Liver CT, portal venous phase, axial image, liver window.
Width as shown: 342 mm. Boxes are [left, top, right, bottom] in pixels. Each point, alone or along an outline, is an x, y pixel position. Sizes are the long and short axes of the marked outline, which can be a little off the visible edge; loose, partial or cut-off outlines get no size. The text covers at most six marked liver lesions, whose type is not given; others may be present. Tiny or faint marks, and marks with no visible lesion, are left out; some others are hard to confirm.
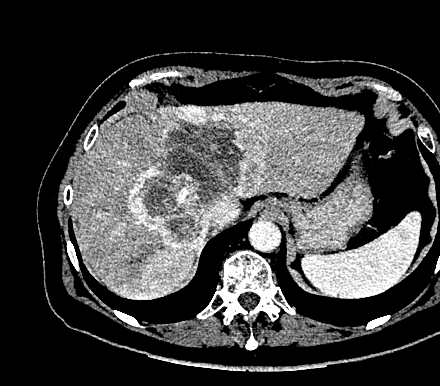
On this image: Lobulated lesion with heterogeneous contrast enhancement in the liver, about 110 x 82 mm overall. It enhances only in part, measuring from about 20 to 125 HU. It may consist of adjoining lesions. Its bounding box is [130, 108, 260, 243].
IMPRESSION: Lobulated lesion with heterogeneous contrast enhancement in the liver, up to 11.0 cm here.